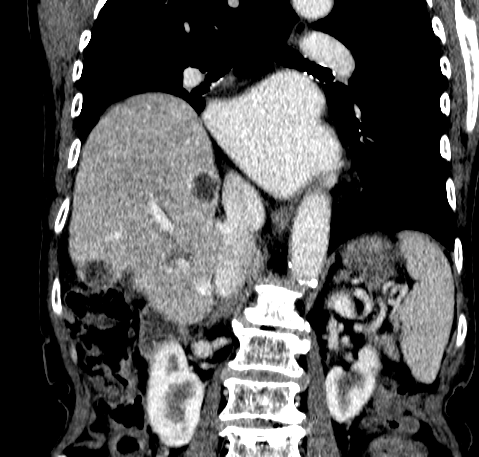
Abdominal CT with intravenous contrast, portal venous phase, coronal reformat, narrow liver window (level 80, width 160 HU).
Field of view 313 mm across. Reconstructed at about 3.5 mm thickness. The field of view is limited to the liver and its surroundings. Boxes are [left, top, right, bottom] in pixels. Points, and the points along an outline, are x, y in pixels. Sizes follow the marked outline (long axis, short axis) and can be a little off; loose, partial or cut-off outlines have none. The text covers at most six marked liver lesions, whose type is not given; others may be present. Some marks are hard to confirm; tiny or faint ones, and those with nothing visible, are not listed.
{"findings": "This plane shows two marked liver lesions. (1) 2.0 x 1.7 cm hypoattenuating lesion in the right hepatic lobe, within [193, 173, 217, 201]. (2) 1.9 x 1.6 cm hypoattenuating, poorly enhancing lesion in the right hepatic lobe, within [83, 261, 110, 285].", "appearance": "Lesion 1 measures about 40 HU against about 100 HU in the liver around it. It is well circumscribed.", "impression": "Two liver lesions in the right lobe, the largest 2.0 cm on this plane."}